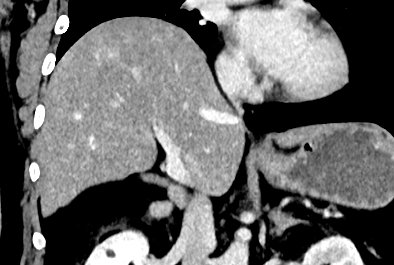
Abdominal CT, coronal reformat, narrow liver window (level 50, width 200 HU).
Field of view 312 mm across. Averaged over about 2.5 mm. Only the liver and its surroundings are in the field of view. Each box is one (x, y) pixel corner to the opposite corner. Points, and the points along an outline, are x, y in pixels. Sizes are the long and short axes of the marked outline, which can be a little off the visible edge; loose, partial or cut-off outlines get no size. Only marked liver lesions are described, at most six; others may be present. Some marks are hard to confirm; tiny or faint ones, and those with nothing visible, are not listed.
On this image: There is a rounded slightly hyperattenuating lesion in the right hepatic lobe, measuring about 21 by 18 mm. Its attenuation is about 85 HU; the adjacent liver is about 70 HU. Position: (94, 44) to (119, 62).
Conclusion: Rounded slightly hyperattenuating lesion in the right hepatic lobe, up to 2.1 cm here.